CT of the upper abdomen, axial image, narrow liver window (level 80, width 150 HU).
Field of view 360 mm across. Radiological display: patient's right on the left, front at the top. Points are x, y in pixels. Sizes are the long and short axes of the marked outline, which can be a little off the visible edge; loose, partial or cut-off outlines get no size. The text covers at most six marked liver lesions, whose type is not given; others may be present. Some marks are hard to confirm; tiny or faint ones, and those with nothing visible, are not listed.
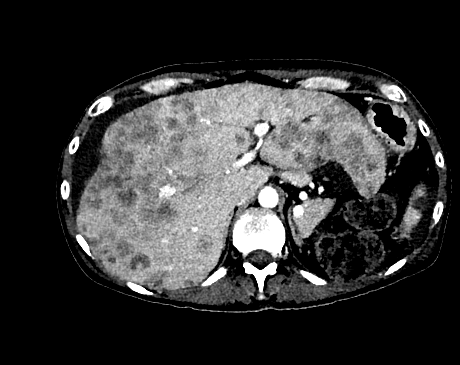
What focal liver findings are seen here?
This slice shows five marked liver lesions. (1) Large mildly hypoattenuating mass mainly in the right lobe, at (141, 155). (2) Large hypoattenuating mass lesion mainly in the left lobe, at (313, 147). (3) Hypoattenuating lesion in the right lobe, toward the back, at (156, 281). (4) 1.3 x 1.2 cm rounded hypoattenuating focal lesion in the liver, at (205, 244). (5) 0.7 cm hypoattenuating lesion in the liver, at (240, 139). Lesion 5 is too small to characterize.
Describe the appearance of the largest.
Lesion 1 measures about 85 HU against about 100 HU in the liver around it. It could be a cluster of lesions or two adjacent lesions that have merged.